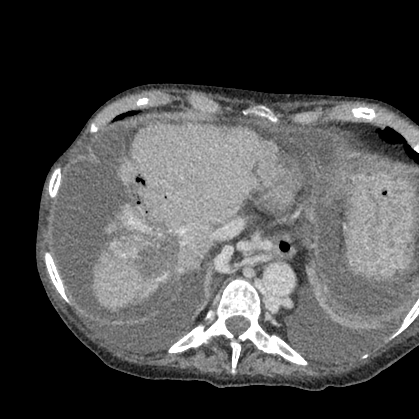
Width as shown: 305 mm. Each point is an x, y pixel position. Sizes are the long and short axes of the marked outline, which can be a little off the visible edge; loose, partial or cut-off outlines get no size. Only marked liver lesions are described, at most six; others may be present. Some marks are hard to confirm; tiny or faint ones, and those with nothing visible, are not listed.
Portal venous liver CT, axial image, soft-tissue window.
- Findings: This slice shows a hypoattenuating mass in the right liver lobe.
- Appearance: Its attenuation is about 55 HU; the adjacent liver is about 95 HU. It enhances only in part, measuring from about 30 to 110 HU.
- Position: (154, 258).
- Impression: Hypoattenuating mass in the right liver lobe.